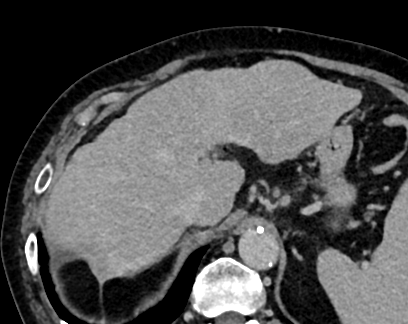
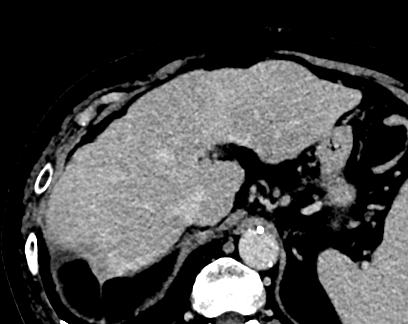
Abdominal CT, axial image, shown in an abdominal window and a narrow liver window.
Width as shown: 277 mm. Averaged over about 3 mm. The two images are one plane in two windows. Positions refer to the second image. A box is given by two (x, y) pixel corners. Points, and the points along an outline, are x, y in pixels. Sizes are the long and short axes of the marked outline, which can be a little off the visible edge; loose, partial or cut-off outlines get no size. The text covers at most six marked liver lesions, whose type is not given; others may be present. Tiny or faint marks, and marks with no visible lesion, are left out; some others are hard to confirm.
Description: A hypoattenuating lesion is seen in the right lobe, toward the back; it measures about 6 mm on this slice. It is too small to characterize. Outline: (85, 246) (90, 246) (92, 249) (91, 251) (85, 251).
Conclusion: Hypoattenuating lesion, 6 mm, in the right lobe.